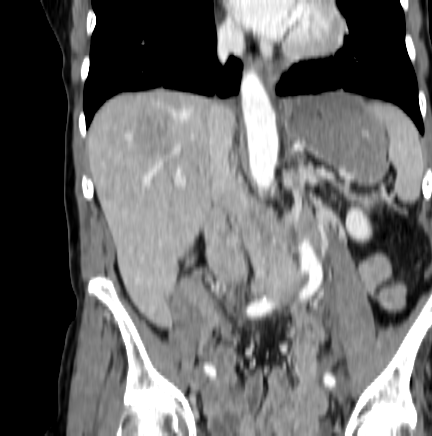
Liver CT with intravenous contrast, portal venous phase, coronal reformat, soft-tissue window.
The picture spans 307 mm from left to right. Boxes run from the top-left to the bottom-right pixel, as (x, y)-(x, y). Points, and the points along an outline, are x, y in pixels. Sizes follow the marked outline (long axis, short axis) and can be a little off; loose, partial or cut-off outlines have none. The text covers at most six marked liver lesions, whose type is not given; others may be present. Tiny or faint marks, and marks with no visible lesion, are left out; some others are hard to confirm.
- Findings: A hypoattenuating mass lesion is seen in the right lobe; it measures about 32 by 28 mm on this plane.
- Appearance: It measures about 90 HU against about 115 HU in the liver around it.
- Position: It lies within (134, 116)-(175, 154).
- Impression: Hypoattenuating mass lesion, 3.2 cm, in the right lobe.